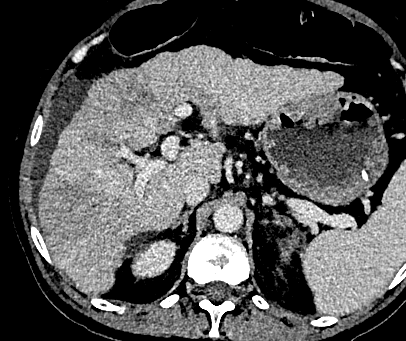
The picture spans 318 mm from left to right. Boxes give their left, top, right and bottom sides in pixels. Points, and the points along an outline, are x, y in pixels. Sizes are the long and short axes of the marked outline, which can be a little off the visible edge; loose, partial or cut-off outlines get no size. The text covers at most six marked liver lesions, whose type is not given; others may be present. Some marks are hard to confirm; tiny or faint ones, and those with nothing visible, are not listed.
CT of the liver with intravenous contrast, portal venous phase, axial image, liver window, W 160 L 50.
- Findings: There are three marked areas on this slice; they are parts of two liver lesions. (1a) Part with heterogeneous contrast enhancement in the liver, at (136, 101). (2) Lobulated mildly hypoattenuating lesion, in the right lobe, at (73, 196). (1b) Faintly hypoattenuating part in the right lobe, at (101, 136).
- Appearance: Part 1a's outline is notched, as when neighboring lesions touch.
- Impression: Multiple liver lesions.